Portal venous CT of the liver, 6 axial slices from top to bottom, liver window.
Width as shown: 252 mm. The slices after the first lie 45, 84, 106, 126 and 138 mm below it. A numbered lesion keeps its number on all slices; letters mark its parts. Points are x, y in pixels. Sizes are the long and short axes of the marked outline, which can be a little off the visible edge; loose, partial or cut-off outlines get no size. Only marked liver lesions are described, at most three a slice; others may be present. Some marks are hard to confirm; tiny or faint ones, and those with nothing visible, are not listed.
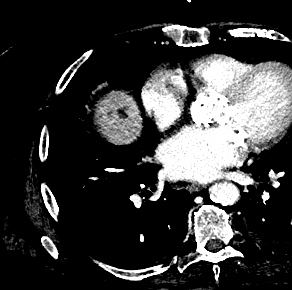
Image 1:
(1) Round hypoattenuating focal lesion in the right liver lobe, about 10 x 10 mm. It measures about 25 HU against about 105 HU in the liver around it. Its margin is well defined. It lies at (122, 112).
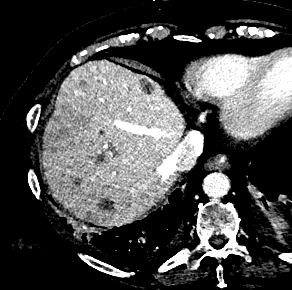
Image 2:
At least five marked liver lesions are seen on this slice. (2) Poorly enhancing, hypoattenuating lesion, 14 x 12 mm, in the right hepatic lobe, posteriorly, at (105, 204). (3) 15 x 11 mm oval hypoattenuating lesion in the liver, at (146, 87). (4) 8 mm hypoattenuating lesion in the right liver lobe, at (101, 157). Lesion 2 measures about 50 HU against about 105 HU in the liver around it. It is well defined.
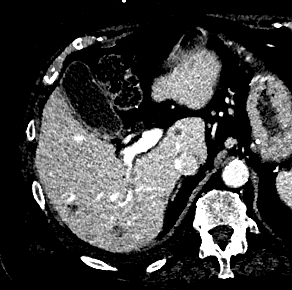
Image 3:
This slice shows at least three marked liver lesions. (5) Rounded hypoattenuating lesion, 11 x 10 mm, in the right liver lobe, posteriorly, at (119, 231). (6) Hypoattenuating focal lesion, 9 x 7 mm, in the right lobe, posteriorly, at (72, 207). (7) Hypoattenuating lesion, 6 mm, in the liver, at (177, 132). At this size, lesions 6 and 7 are too small to characterize. Lesion 5 is hypoattenuating to the liver parenchyma by about 35 HU (70 versus 105 HU).
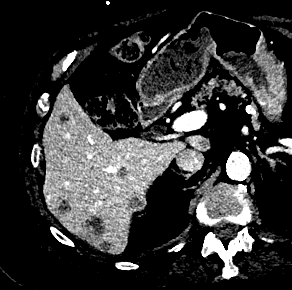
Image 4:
Six marked liver lesions are seen on this slice. (8) Poorly enhancing, hypoattenuating lesion in the right hepatic lobe, toward the back, at (94, 227). (9) Hypoattenuating, poorly enhancing lesion, 11 x 11 mm, in the right lobe, posteriorly, at (63, 206). (10) Round hypoattenuating lesion, 12 x 10 mm, in the right liver lobe, toward the back, at (136, 202). Lesion 8 is hypoattenuating to the liver parenchyma by about 50 HU (60 versus 110 HU).
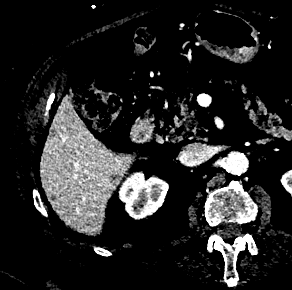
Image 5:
(11) Hypoattenuating lesion in the right hepatic lobe, about 6 mm. At this size it is too small to characterize. Position: (112, 177).
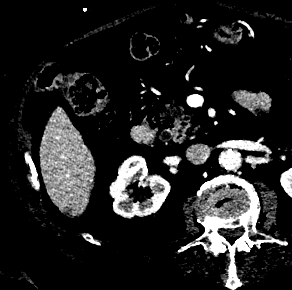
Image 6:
(12) A hypoattenuating lesion is seen in the right hepatic lobe, posteriorly, subcapsular; it measures about 8 mm on this slice. Location on the image: (68, 211).
Summary: The scan holds more than 15 marked liver lesions.